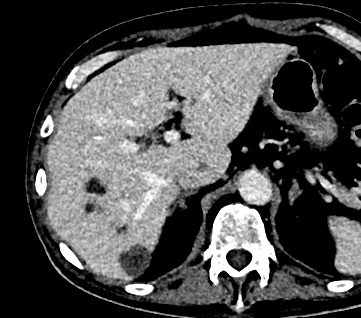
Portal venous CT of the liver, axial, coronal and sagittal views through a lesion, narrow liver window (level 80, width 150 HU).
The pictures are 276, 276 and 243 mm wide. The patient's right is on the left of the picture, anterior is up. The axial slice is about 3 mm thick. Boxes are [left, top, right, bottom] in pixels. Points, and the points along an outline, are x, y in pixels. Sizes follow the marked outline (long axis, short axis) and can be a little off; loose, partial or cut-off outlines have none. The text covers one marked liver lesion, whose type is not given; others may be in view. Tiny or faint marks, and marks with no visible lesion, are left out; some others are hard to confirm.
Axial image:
There is a rounded hypoattenuating, poorly enhancing focal lesion in the right liver lobe, posteriorly, subcapsular, measuring about 2.5 x 2.3 cm. Its attenuation is about 40 HU; the adjacent liver is about 105 HU. Its bounding box is [118, 245, 150, 275].
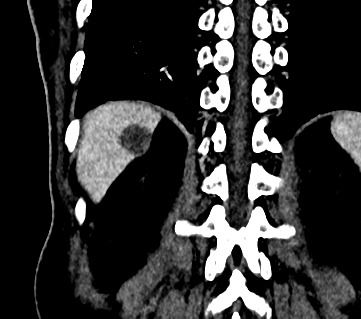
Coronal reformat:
2.5 x 2.4 cm. It lies within [118, 124, 150, 153].
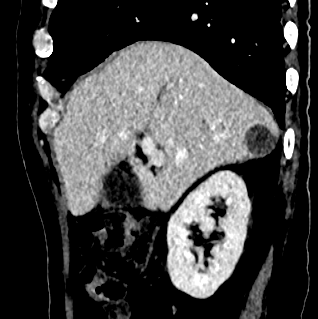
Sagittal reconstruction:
2.4 x 2.3 cm. It lies within [245, 124, 275, 153].
Impression: The lesion has a longest axial diameter of 25 mm over all slices, spans 23 mm from top to bottom and holds about 6.6 mL.